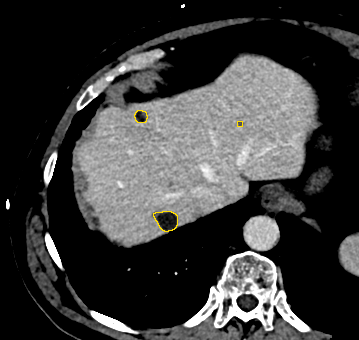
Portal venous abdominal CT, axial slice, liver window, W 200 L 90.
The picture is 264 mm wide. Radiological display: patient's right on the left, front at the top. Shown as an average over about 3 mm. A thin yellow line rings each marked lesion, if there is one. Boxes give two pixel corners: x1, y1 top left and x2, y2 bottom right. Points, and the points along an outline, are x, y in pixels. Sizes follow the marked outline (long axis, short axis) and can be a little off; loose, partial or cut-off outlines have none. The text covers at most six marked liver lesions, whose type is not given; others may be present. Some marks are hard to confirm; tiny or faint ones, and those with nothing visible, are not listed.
On this image: This slice shows three marked liver lesions. (1) Hypoattenuating lesion, 1.8 x 1.4 cm, in the right liver lobe, subcapsular, at (167, 220). (2) 0.9 cm hypoattenuating lesion in the liver, at (140, 116). (3) Hypoattenuating lesion, 0.4 cm, in the left hepatic lobe, at (239, 123). At this size, lesions 2 and 3 are too small to characterize. Lesion 1's attenuation is about 5 HU; the adjacent liver is about 110 HU. It is well defined.
Summary: Three liver lesions in both lobes, the largest 1.8 cm on this slice. All are hypoattenuating to the liver.